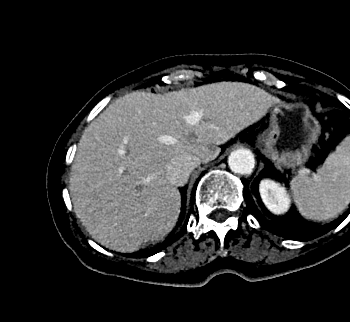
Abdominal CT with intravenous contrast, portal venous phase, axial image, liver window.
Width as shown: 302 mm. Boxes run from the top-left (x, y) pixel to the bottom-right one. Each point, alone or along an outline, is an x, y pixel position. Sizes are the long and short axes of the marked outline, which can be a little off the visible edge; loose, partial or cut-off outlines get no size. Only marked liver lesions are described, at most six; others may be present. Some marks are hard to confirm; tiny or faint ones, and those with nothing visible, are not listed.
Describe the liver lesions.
There is a hypoattenuating lesion in the right lobe, measuring about 4 mm.
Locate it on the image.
It lies within (137, 186) to (140, 189).